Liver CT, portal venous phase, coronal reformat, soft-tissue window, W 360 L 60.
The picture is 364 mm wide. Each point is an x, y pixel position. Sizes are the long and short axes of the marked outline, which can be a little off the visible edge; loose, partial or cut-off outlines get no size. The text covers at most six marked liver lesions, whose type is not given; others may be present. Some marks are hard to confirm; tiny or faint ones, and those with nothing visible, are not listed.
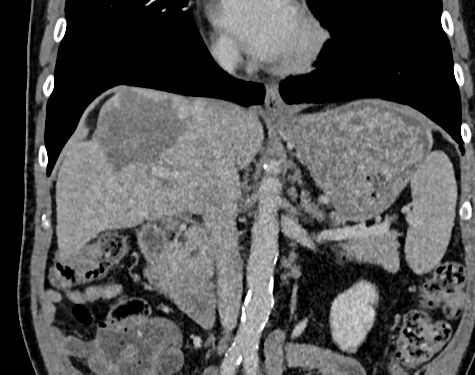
Findings: This plane shows a large poorly enhancing, hypoattenuating lesion in the right lobe. It is hypoattenuating to the liver parenchyma by about 40 HU (50 versus 90 HU). Position: (140, 130).
IMPRESSION: Large poorly enhancing, hypoattenuating lesion in the right lobe.